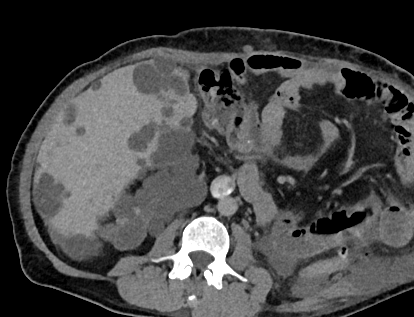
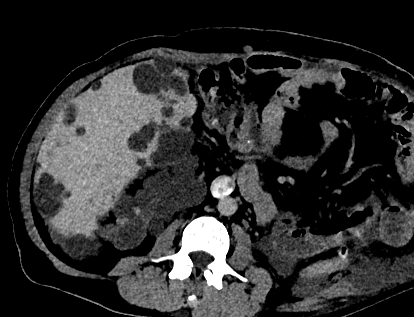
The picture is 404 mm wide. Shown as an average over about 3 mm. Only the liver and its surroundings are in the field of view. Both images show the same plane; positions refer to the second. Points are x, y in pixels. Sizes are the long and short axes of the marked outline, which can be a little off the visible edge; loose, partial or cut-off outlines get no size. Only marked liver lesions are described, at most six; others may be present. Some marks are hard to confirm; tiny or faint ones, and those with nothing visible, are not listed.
Portal venous liver CT, axial slice, shown in an abdominal window and a narrow liver window.
- Findings: This slice shows eight marked areas, which belong to five liver lesions. (1a) Large hypoattenuating part in the liver, at (174, 141). This slice passes near its lower end. (1b) Large hypoattenuating part mostly in the left hepatic lobe, at (160, 79). It is larger on the slices above. (2) Hypoattenuating lesion in the right liver lobe, 4.1 x 3.4 cm overall, at (48, 196). (1c) Hypoattenuating part in the right liver lobe, toward the back, at (78, 247). This slice passes near its lower end. (1d) Hypoattenuating part, in the right hepatic lobe, at (70, 112). This slice passes near its lower end. (3) 1.0 x 0.9 cm round hypoattenuating lesion in the right lobe, at (80, 131).
- Appearance: Part 1a is hypoattenuating to the liver parenchyma by about 70 HU (10 versus 80 HU). It may consist of adjoining lesions.
- Impression: Multiple liver lesions in both lobes. All are hypoattenuating to the liver.